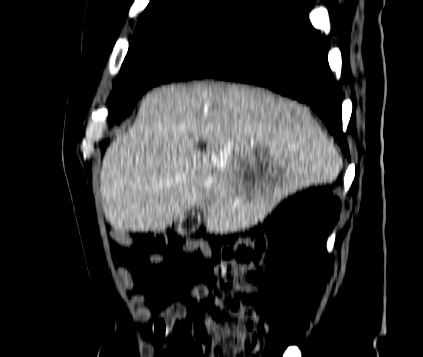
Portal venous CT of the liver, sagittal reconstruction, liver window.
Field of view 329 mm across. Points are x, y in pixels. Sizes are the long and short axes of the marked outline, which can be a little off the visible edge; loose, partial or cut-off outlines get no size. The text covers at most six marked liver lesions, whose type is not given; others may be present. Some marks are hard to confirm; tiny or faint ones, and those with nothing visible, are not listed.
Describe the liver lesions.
Two focal liver lesions are marked on this plane. (1) Hypoattenuating lesion, 45 x 41 mm, in the right liver lobe, at (256, 174). (2) 8 x 6 mm hypoattenuating focal lesion in the right liver lobe, at (201, 145). At this size, lesion 2 is too small to characterize.
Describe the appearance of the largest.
Lesion 1 is hypoattenuating to the liver parenchyma by about 30 HU (60 versus 90 HU).